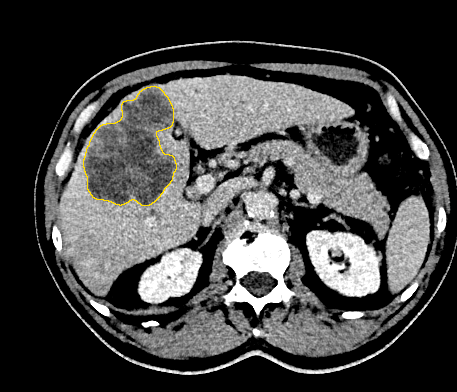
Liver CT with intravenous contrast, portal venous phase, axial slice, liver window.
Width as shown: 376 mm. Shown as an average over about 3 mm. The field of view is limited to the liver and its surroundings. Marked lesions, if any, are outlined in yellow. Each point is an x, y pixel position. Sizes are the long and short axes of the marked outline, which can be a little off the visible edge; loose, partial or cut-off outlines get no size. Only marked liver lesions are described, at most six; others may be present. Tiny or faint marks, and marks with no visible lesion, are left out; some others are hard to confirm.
{"findings": "There is a poorly enhancing, hypoattenuating lesion mostly in the right hepatic lobe, measuring about 104 by 74 mm.", "appearance": "It measures about 40 HU against about 85 HU in the liver around it.", "impression": "Poorly enhancing, hypoattenuating lesion mostly in the right hepatic lobe, up to 10.4 cm here."}